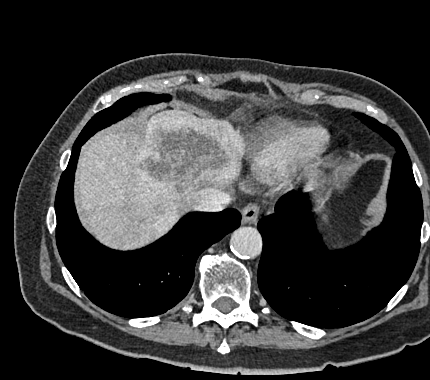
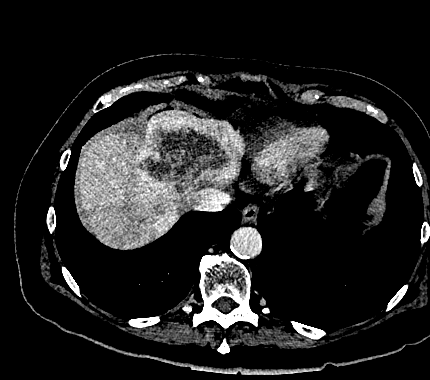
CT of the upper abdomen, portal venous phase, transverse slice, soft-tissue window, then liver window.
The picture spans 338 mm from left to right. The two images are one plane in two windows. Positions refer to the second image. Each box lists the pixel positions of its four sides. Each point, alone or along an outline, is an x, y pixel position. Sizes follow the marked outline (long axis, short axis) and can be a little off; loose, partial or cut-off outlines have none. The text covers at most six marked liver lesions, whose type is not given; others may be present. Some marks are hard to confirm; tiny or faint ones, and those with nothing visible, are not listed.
{"findings": "There is a mass lesion with heterogeneous enhancement in the liver, measuring about 8.5 x 7.8 cm.", "appearance": "It enhances only in part, measuring from about 25 to 140 HU.", "position": "left=137, top=112, right=239, bottom=205.", "impression": "Mass lesion with heterogeneous enhancement in the liver, 8.5 cm on this slice."}